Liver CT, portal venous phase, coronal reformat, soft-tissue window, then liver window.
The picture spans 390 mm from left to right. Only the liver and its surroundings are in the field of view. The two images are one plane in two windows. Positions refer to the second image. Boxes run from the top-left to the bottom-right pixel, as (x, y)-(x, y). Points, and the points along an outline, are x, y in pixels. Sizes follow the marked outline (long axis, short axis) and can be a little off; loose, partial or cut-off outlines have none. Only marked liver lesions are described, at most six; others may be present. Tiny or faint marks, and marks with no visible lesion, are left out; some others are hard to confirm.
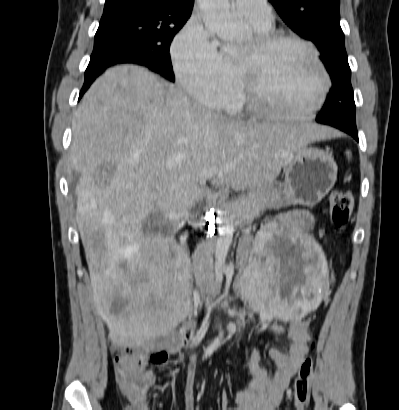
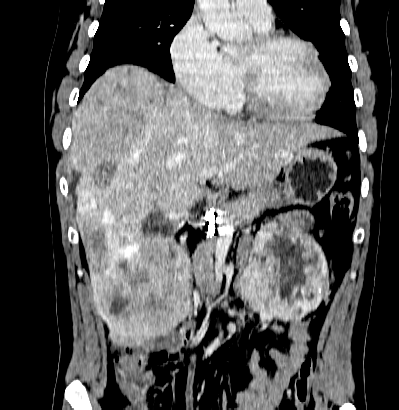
This plane shows at least four marked liver lesions. (1) Large lobulated slightly hypoattenuating lesion, mainly in the right lobe, subcapsular, at (115, 120). (2) Large lobulated lesion with heterogeneous enhancement in the right hepatic lobe, at (120, 299). (3) Hypoattenuating mass, 4.7 x 2.1 cm, in the right lobe, outline (86, 225) (91, 225) (92, 227) (98, 227) (99, 229) (102, 229) (105, 236) (108, 248) (108, 259) (105, 265) (103, 266) (100, 271) (96, 271) (94, 269) (93, 264) (88, 253) (88, 248) (85, 241). (4) Slightly hyperattenuating lesion, in the left hepatic lobe, at (283, 157). Lesion 1 is hypoattenuating to the liver parenchyma by about 10 HU (80 versus 90 HU). It may consist of adjoining lesions.